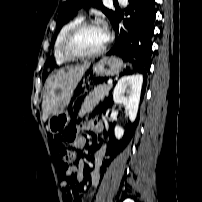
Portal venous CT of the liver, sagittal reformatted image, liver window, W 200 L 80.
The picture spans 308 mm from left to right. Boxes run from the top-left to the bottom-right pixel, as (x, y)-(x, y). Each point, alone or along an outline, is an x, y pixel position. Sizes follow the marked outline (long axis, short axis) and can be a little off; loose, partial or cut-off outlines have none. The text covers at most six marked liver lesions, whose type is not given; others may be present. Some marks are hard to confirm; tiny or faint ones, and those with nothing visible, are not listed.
{"findings": "This plane shows three marked liver lesions. (1) Round poorly enhancing, hypoattenuating lesion, in the left hepatic lobe, at (58, 91). Only its margin lies in this plane. (2) Hypoattenuating lesion in the left lobe, at (55, 72). This plane passes near its edge. (3) 8 x 6 mm hypoattenuating focal lesion in the left hepatic lobe, outline (64, 68) (67, 68) (68, 70) (67, 71) (65, 71) (64, 70). At this size, lesion 3 is too small to characterize.", "appearance": "Lesion 1's attenuation is about 55 HU; the adjacent liver is about 100 HU.", "impression": "Multiple liver lesions in the left lobe. All are hypoattenuating to the liver."}